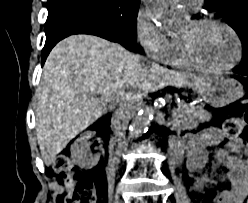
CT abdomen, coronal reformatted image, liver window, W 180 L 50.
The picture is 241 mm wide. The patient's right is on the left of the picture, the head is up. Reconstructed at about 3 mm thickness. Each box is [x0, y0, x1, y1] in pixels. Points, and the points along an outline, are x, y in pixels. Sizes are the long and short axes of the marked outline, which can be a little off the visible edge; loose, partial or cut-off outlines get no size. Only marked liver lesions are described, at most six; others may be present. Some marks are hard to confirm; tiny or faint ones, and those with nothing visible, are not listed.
On this image: This plane shows a round hypoattenuating lesion in the liver, about 13 by 11 mm. It measures about 25 HU against about 65 HU in the liver around it. Its edge follows 143,58 147,58 150,60 151,66 149,68 144,68 141,66 139,62.
IMPRESSION: Round hypoattenuating lesion, 1.3 cm, in the liver.